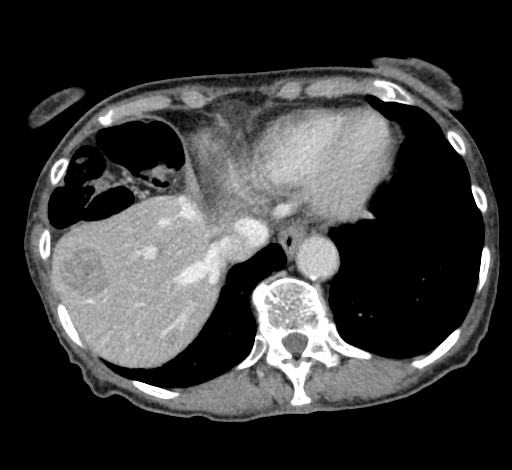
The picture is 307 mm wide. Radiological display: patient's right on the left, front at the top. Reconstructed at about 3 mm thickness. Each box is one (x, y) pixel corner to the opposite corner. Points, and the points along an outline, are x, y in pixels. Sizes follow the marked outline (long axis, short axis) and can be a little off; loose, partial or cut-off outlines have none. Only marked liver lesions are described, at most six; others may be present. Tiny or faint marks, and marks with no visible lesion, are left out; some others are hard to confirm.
CT of the liver with intravenous contrast, portal venous phase, axial image, soft-tissue window, W 350 L 50.
Findings: Hypoattenuating mass in the right lobe, about 31 x 27 mm. It is hypoattenuating to the liver parenchyma by about 30 HU (80 versus 110 HU). It lies within (59, 248) to (107, 295).
Summary: Hypoattenuating mass in the right lobe, up to 3.1 cm here.